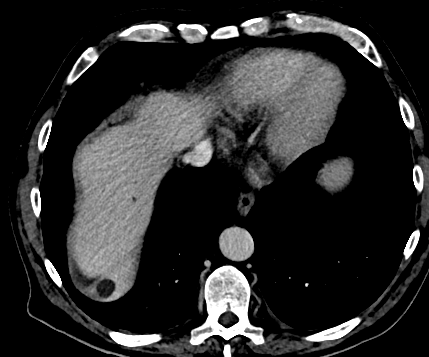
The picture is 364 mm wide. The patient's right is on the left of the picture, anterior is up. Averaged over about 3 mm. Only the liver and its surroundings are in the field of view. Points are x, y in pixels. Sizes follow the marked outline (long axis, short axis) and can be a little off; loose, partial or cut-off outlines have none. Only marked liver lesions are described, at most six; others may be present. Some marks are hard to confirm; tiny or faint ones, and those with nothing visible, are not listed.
CT of the liver with intravenous contrast, portal venous phase, axial slice, liver window.
{"findings": "This slice shows two marked liver lesions. (1) 17 by 16 mm round hypoattenuating focal lesion in the right liver lobe, toward the back, at (105, 288). (2) 5 mm hypoattenuating focal lesion in the right hepatic lobe, at (134, 199). At this size, lesion 2 is too small to characterize.", "appearance": "Lesion 1's attenuation is about 10 HU; the adjacent liver is about 105 HU. It is well defined.", "impression": "Multiple liver lesions in the right lobe, up to 1.7 cm here."}